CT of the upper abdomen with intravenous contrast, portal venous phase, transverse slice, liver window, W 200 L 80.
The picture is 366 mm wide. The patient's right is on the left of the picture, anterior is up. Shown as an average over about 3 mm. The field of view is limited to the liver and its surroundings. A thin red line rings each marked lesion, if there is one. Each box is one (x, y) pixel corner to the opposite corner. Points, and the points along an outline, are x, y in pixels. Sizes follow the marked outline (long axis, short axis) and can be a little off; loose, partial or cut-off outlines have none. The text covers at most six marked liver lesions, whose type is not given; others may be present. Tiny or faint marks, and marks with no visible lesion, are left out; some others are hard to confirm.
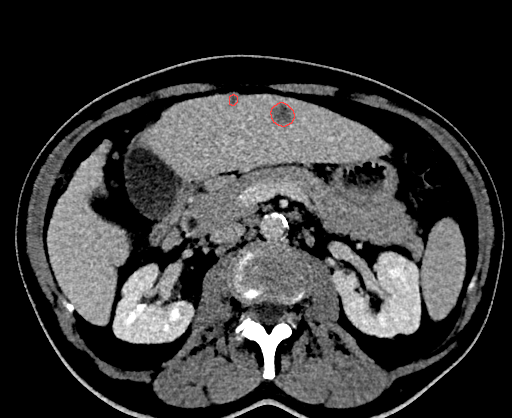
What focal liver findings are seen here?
Two focal liver lesions are marked on this slice. (1) Rounded hypoattenuating, poorly enhancing lesion, 16 by 15 mm, in the left lobe, at (282, 114). (2) 7 by 5 mm hypoattenuating lesion in the left hepatic lobe, at (233, 99). Lesion 2 is too small to characterize.
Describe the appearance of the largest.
Lesion 1 measures about 55 HU against about 100 HU in the liver around it.